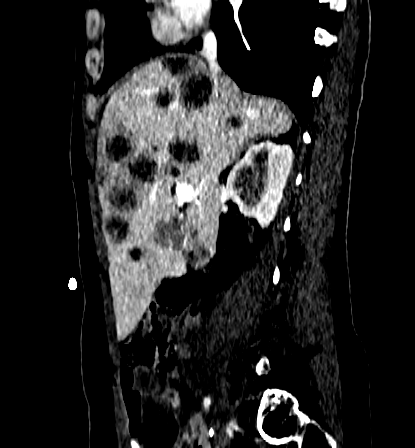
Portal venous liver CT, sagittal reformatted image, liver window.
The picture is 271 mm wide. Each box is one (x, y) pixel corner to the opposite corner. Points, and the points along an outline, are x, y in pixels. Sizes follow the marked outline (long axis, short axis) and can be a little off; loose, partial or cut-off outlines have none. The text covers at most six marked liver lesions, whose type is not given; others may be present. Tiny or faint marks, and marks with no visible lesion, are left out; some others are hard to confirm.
On this image: There are seven marked areas on this plane; they are parts of six liver lesions. (1a) Large hypoattenuating part in the liver, at (138, 165). (2) Lobulated hypoattenuating mass lesion, 42 by 25 mm overall, in the liver, within (163, 55) to (212, 109). (3) 40 by 24 mm hypoattenuating mass lesion in the liver, within (155, 216) to (208, 263). (4) Hypoattenuating focal lesion, 12 by 11 mm, in the liver, within (155, 92) to (172, 107). (5) 10 by 9 mm hypoattenuating focal lesion in the liver, within (130, 248) to (142, 259). (6) Hypoattenuating lesion, 9 by 7 mm, in the liver, within (229, 117) to (239, 128). At this size, lesion 6 is too small to characterize. Part 1a measures about 65 HU against about 140 HU in the liver around it. It is partially enhancing. It could be a cluster of lesions or two adjacent lesions that have merged.
IMPRESSION: Multiple liver lesions. All are hypoattenuating to the liver.